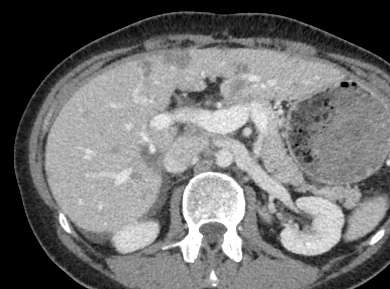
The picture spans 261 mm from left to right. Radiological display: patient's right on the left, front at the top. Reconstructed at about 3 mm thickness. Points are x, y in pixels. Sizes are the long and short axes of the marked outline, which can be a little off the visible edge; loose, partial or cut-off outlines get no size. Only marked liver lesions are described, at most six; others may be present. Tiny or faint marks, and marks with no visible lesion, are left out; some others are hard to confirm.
CT of the liver with intravenous contrast, portal venous phase, axial slice, soft-tissue window.
Description: This slice shows at least three marked liver lesions. (1) 17 by 11 mm hypoattenuating focal lesion in the left lobe, at (182, 59). (2) Ovoid hypoattenuating lesion, 10 by 7 mm, in the liver, at (145, 64). (3) Hypoattenuating lesion, 7 mm, in the left hepatic lobe, at (243, 69). Lesion 3 is too small to characterize. Lesion 1 measures about 70 HU against about 125 HU in the liver around it.
Impression: Multiple liver lesions, up to 1.7 cm here. All are hypoattenuating to the liver.